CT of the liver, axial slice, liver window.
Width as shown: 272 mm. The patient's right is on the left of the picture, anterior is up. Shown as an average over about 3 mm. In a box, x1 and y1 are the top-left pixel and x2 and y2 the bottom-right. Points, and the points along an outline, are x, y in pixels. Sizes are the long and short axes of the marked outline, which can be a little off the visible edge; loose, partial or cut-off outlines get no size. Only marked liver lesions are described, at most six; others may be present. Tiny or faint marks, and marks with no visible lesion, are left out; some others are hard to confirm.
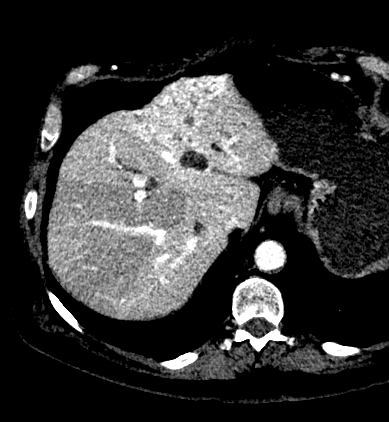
{"findings": "Hypoattenuating lesion in the liver, about 2.0 x 1.2 cm.", "appearance": "Its attenuation is about 35 HU; the adjacent liver is about 130 HU. It is well circumscribed.", "position": "Its bounding box is x1=180 y1=150 x2=207 y2=169.", "impression": "Hypoattenuating lesion, 2.0 cm, in the liver."}